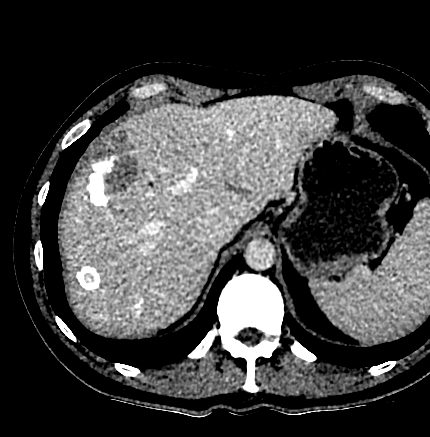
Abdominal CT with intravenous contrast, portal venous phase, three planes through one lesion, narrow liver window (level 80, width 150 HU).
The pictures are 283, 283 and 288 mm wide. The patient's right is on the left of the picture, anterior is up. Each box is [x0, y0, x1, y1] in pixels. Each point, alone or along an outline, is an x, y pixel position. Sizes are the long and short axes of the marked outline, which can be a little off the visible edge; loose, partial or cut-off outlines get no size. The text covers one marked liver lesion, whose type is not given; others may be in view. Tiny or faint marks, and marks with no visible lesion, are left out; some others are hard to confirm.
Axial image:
This slice shows a heterogeneous lesion mainly in the right lobe, about 5.1 x 3.4 cm. A markedly hyperattenuating focus of over 500 HU lies within it at (97, 197). Outline: 117,132 124,133 131,144 132,153 138,163 138,170 134,180 125,189 113,191 102,184 100,192 104,194 105,201 102,204 96,204 90,200 88,190 88,180 93,171 91,149 97,142.
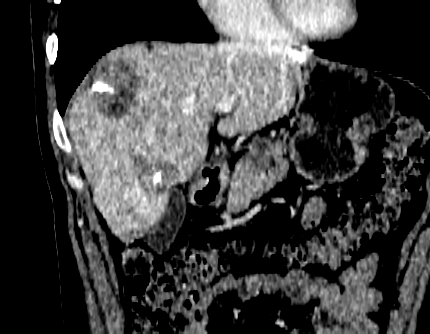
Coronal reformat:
4.0 x 3.3 cm. Its outline runs through 103,61 124,61 124,63 128,64 128,66 131,67 131,69 134,70 138,76 139,87 134,105 130,109 129,114 125,114 124,117 104,117 104,115 100,114 94,105 92,76 96,67 98,67 99,64 102,64.
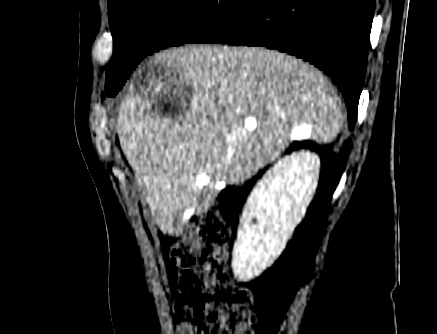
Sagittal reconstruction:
4.3 x 3.4 cm. Its outline runs through 149,61 168,61 169,64 173,64 174,67 180,70 183,78 191,88 188,111 182,114 181,117 177,117 176,120 169,120 168,117 158,117 152,111 149,103 134,93 132,87 133,76 139,73.
IMPRESSION: The lesion spans 34 mm transverse, 48 mm anteroposterior and 40 mm craniocaudal, volume about 24 mL.